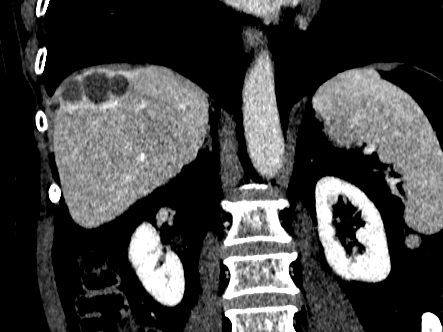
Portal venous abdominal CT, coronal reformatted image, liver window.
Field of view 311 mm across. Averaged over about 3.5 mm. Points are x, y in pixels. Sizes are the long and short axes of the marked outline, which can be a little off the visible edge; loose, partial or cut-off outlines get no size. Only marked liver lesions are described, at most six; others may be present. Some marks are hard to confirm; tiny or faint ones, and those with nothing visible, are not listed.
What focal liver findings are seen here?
A poorly enhancing, hypoattenuating lesion is seen in the right hepatic lobe; it measures about 49 x 23 mm on this plane.
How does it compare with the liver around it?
It is hypoattenuating to the liver parenchyma by about 60 HU (55 versus 115 HU). It is well defined.